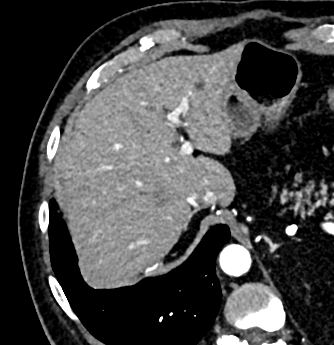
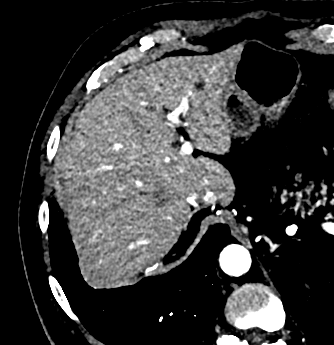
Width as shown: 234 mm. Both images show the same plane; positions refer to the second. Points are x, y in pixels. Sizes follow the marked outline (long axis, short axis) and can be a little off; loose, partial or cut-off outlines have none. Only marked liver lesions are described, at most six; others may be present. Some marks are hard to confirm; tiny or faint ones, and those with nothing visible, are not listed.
Abdominal CT, axial image, soft-tissue window, then liver window.
On this image: Hypoattenuating focal lesion in the left lobe, about 0.7 cm. At this size it is too small to characterize. It lies at (199, 85).
IMPRESSION: Hypoattenuating focal lesion, 7 mm, in the left lobe.